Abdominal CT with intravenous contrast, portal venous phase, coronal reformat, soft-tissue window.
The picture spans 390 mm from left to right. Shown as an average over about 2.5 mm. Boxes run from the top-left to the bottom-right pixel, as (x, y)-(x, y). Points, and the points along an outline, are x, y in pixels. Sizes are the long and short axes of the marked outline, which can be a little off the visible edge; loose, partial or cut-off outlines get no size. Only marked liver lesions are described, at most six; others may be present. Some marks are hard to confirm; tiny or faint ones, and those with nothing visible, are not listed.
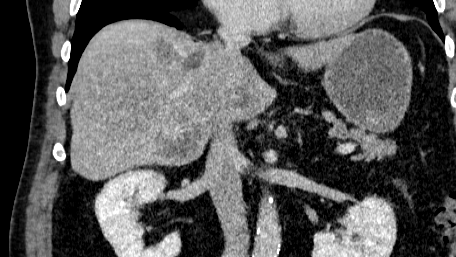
On this image: Three marked liver lesions are seen on this plane. (1) Lobulated hypoattenuating mass lesion, mainly in the right lobe, at (182, 144). (2) Mass with heterogeneous enhancement mostly in the right hepatic lobe, at (170, 47). (3) Rounded hypoattenuating lesion, 2.3 x 2.2 cm, in the liver, within (226, 84)-(251, 108). Lesion 1's attenuation is about 55 HU; the adjacent liver is about 95 HU. It enhances only in part, measuring from about 20 to 105 HU. It may consist of adjoining lesions.
Impression: Three liver lesions on this plane.